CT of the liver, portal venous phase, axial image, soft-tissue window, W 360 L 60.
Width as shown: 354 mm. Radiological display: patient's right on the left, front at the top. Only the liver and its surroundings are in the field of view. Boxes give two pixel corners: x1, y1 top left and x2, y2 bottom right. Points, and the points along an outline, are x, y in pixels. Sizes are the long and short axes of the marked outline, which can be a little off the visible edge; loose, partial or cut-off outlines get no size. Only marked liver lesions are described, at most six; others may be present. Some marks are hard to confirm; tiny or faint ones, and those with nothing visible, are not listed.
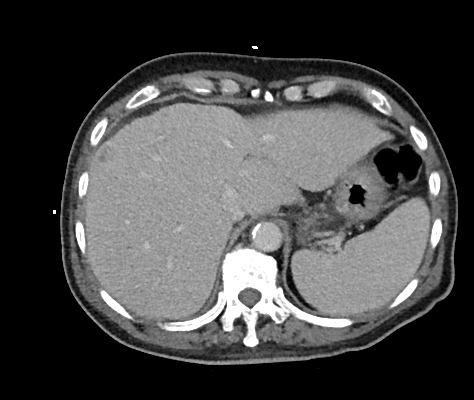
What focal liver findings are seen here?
This slice shows a hypoattenuating focal lesion in the right hepatic lobe, about 12 x 10 mm.
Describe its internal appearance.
It measures about 80 HU against about 100 HU in the liver around it.
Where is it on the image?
Location on the image: x1=98 y1=146 x2=112 y2=161.